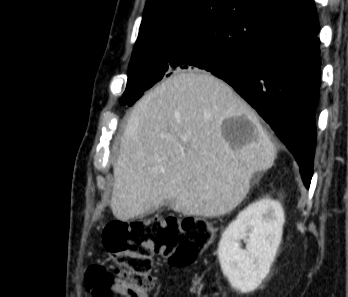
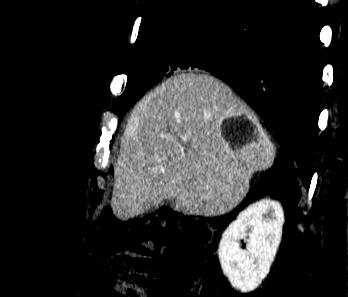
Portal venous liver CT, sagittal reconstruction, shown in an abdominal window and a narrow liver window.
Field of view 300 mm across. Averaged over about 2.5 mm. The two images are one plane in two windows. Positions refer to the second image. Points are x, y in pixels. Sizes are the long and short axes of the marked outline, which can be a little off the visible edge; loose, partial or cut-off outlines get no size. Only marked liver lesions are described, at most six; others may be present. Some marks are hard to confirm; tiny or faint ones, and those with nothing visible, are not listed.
- Findings: Round poorly enhancing, hypoattenuating mass lesion in the right hepatic lobe, posteriorly, about 31 by 29 mm.
- Appearance: Its attenuation is about 45 HU; the adjacent liver is about 110 HU.
- Impression: Round poorly enhancing, hypoattenuating mass lesion in the right hepatic lobe, 3.1 cm on this plane.